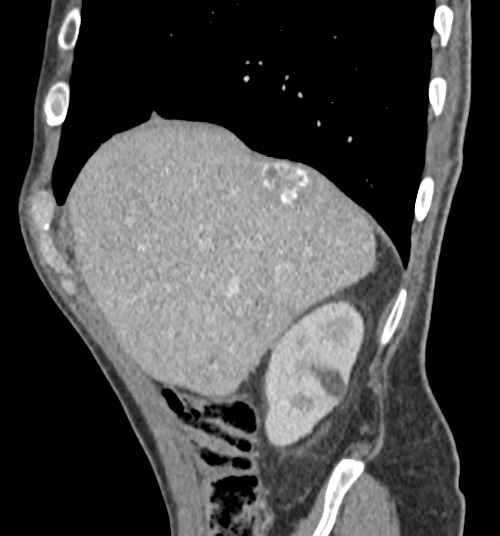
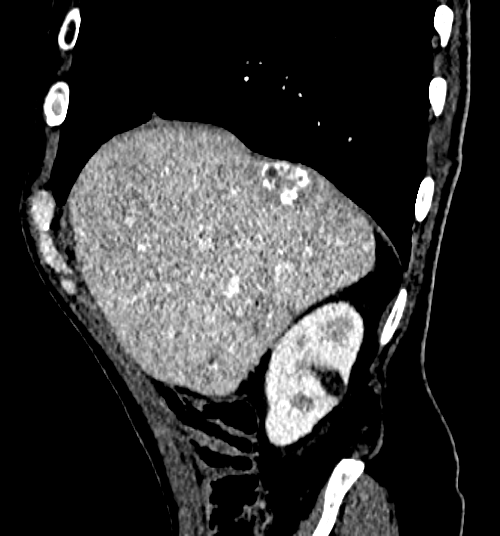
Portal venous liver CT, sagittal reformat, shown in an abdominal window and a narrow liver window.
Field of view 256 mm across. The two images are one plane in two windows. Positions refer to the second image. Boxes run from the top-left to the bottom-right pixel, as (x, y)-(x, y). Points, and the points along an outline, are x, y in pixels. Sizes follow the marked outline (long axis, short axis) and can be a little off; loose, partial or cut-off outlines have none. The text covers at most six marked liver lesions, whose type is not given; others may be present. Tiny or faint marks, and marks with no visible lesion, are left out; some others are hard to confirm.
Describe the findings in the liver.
There is a rounded heterogeneous lesion in the right liver lobe, subcapsular, measuring about 24 by 21 mm.
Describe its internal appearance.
Its attenuation is heterogeneous, from about 60 to 190 HU.
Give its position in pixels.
Its edge follows (279, 164) (296, 166) (308, 178) (308, 187) (303, 197) (295, 204) (277, 202) (271, 199) (264, 189) (264, 174) (267, 168) (278, 166).